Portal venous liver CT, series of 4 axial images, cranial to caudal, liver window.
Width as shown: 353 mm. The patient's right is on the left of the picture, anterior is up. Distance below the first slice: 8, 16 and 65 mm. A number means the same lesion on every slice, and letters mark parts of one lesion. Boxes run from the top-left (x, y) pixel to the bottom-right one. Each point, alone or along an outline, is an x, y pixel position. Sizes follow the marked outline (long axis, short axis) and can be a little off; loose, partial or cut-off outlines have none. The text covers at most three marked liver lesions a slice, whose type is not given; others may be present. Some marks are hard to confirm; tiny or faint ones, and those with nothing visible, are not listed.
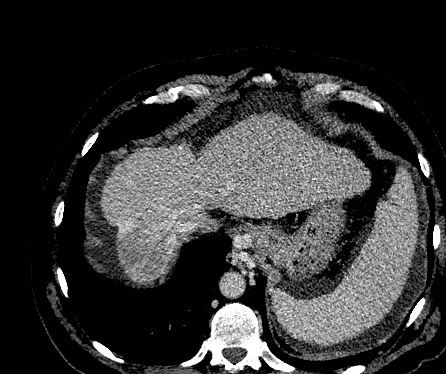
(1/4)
(1) Faintly hypoattenuating mass lesion mostly in the right hepatic lobe, about 46 by 39 mm. It measures about 70 HU against about 85 HU in the liver around it. Its bounding box is (119, 226) to (169, 278).
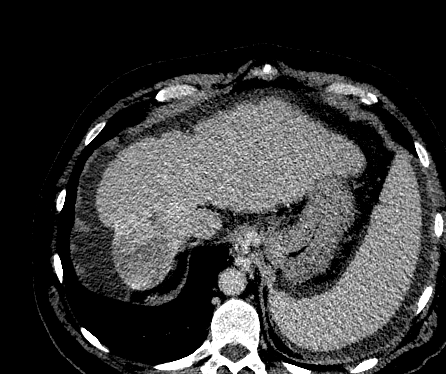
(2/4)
(1) Hypoattenuating lesion mostly in the right hepatic lobe. Its attenuation is about 65 HU; the adjacent liver is about 90 HU. Position: (142, 256).
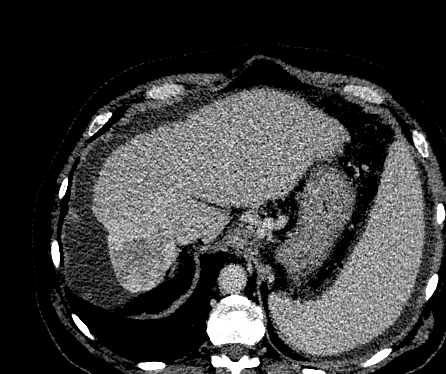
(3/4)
(1) This slice shows a slightly hypoattenuating mass in the right lobe, toward the back. It is hypoattenuating to the liver parenchyma by about 15 HU (70 versus 85 HU). Location on the image: (139, 261).
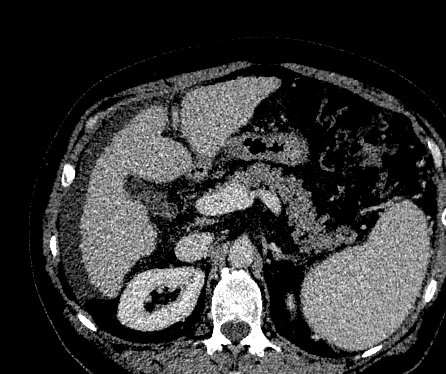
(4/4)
(2) There is a hypoattenuating lesion in the left liver lobe, measuring about 4 mm. At this size it is too small to characterize. Location on the image: (216, 123) to (219, 126).
IMPRESSION: The scan holds two marked liver lesions in both lobes.